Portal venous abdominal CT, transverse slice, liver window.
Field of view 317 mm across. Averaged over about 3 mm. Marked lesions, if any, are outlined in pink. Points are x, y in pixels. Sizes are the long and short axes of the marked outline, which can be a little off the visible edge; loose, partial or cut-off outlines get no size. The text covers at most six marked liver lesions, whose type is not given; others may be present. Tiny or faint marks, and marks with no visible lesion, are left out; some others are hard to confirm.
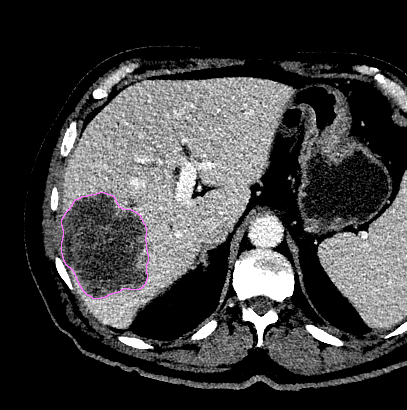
{"findings": "Hypoattenuating mass in the right hepatic lobe, about 84 x 67 mm.", "appearance": "It measures about 30 HU against about 95 HU in the liver around it.", "impression": "Hypoattenuating mass in the right hepatic lobe, up to 8.4 cm here."}